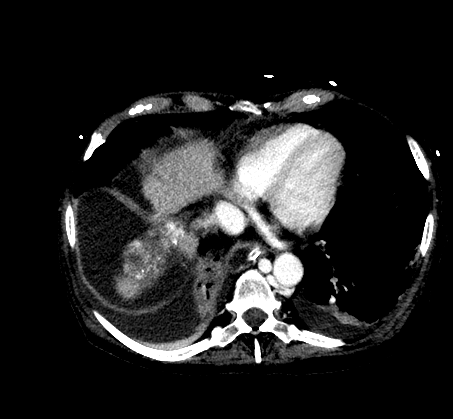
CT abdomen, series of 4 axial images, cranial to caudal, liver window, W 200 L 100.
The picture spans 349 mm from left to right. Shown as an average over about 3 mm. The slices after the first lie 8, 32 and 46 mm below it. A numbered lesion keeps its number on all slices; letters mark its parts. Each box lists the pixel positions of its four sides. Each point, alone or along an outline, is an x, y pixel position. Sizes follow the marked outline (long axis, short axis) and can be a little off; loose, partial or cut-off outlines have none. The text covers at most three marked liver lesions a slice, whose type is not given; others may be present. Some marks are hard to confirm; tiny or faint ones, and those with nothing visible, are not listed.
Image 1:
(1) Hypoattenuating mass in the right hepatic lobe. It measures about 80 HU against about 115 HU in the liver around it. It is heterogeneous, ranging from about 50 to 115 HU. It lies at (155, 251).
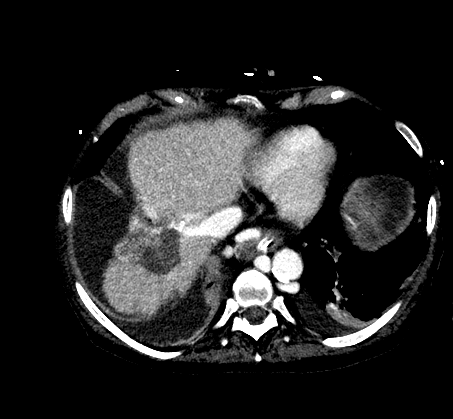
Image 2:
(1) A hypoattenuating lesion is seen in the right hepatic lobe; it measures about 51 by 33 mm on this slice. It is hypoattenuating to the liver parenchyma by about 50 HU (65 versus 115 HU). It is heterogeneous, ranging from about 40 to 100 HU. It lies within left=116, top=229, right=179, bottom=273.
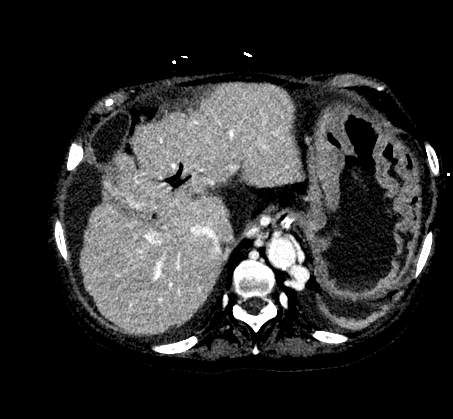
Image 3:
No focal liver lesion is marked on this slice. The liver measures about 125 HU.
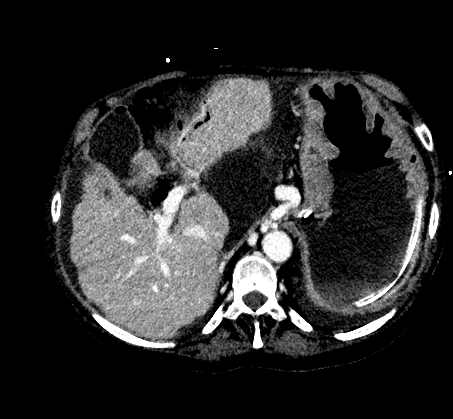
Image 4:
(2) There is a hypoattenuating lesion in the right hepatic lobe, measuring about 7 mm. It is too small to characterize. Its bounding box is left=103, top=189, right=110, bottom=197.
Summary: These slices show two marked liver lesions in the right lobe.